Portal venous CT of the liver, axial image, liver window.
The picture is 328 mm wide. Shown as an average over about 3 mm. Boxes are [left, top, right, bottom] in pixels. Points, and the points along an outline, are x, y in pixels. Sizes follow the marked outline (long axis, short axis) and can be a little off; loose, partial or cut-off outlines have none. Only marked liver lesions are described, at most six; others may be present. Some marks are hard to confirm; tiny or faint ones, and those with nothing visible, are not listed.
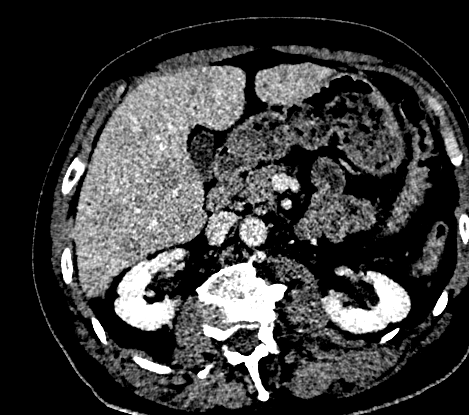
Description: There are at least four marked areas on this slice; they are parts of at least three liver lesions. (1a) Faintly hypoattenuating part, in the right lobe, at (110, 215). This slice passes near its lower end. (2) Round hypoattenuating lesion, 20 x 19 mm, in the liver, outline 163,162 167,162 174,168 179,176 178,183 173,188 165,190 156,187 153,183 153,172 158,164. (3) Slightly hypoattenuating lesion, in the right hepatic lobe, at (93, 278). This slice passes near its lower end. (1b) Hypoattenuating part, in the right lobe, at (128, 245). This slice passes near its lower end. Part 1a's attenuation is about 90 HU; the adjacent liver is about 105 HU.
Summary: Multiple liver lesions. All are hypoattenuating to the liver.